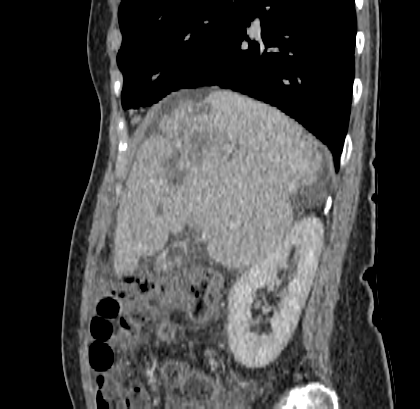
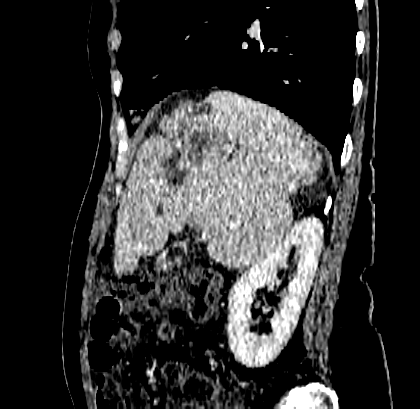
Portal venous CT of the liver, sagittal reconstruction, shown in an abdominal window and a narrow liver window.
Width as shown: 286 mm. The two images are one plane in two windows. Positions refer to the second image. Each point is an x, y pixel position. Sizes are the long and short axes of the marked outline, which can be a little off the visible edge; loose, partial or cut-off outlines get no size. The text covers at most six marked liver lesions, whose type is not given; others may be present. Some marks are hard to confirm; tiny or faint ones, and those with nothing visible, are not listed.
{"findings": "This plane shows a large hypoattenuating mass mainly in the right lobe.", "appearance": "It measures about 75 HU against about 95 HU in the liver around it. It enhances only in part, measuring from about 35 to 110 HU.", "position": "It lies at (198, 135).", "impression": "Large hypoattenuating mass mainly in the right lobe on this plane."}